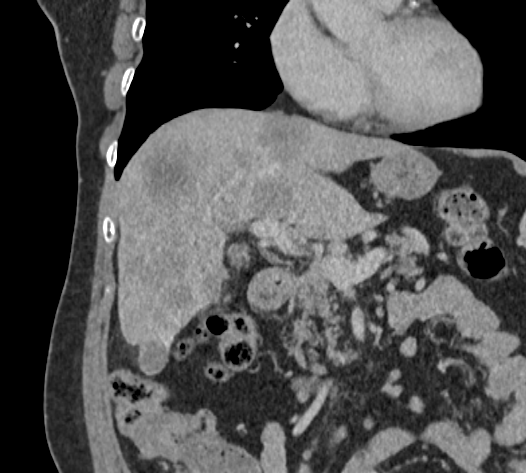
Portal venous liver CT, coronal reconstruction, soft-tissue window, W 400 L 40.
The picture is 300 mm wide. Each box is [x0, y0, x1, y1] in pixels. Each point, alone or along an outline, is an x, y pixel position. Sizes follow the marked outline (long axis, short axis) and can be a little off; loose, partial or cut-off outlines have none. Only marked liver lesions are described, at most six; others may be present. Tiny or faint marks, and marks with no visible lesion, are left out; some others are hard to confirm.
Description: There are at least seven marked areas on this plane; they are parts of at least five liver lesions. (1) Hypoattenuating, poorly enhancing mass, 39 x 35 mm, in the right hepatic lobe, within [140, 139, 201, 202]. (2a) Hypoattenuating part, in the right liver lobe, at (167, 273). (3a) Round hypoattenuating part, 31 x 27 mm, in the liver, subcapsular, within [258, 114, 309, 160]. (4) Hypoattenuating focal lesion, 24 x 23 mm, in the liver, within [252, 179, 291, 216]. (5) Poorly enhancing, hypoattenuating lesion, 19 x 18 mm, in the right hepatic lobe, within [140, 342, 167, 371]. (2b) 17 x 12 mm poorly enhancing, hypoattenuating part in the right lobe, subcapsular, within [202, 270, 224, 297]. Lesion 1 is hypoattenuating to the liver parenchyma by about 30 HU (50 versus 80 HU).
Conclusion: Multiple liver lesions. All are hypoattenuating to the liver.